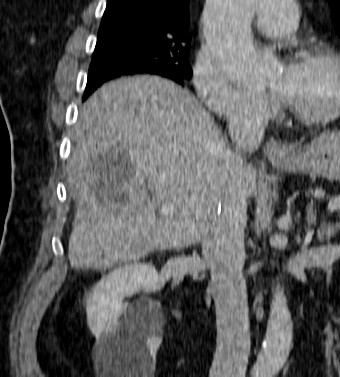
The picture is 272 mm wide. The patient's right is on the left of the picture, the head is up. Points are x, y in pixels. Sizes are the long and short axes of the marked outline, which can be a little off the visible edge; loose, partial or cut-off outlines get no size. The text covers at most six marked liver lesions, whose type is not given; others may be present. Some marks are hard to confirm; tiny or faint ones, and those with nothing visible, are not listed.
CT of the upper abdomen, coronal reconstruction, abdominal window (level 50, width 350 HU).
- Findings: Hypoattenuating mass in the right liver lobe, about 5.2 x 4.0 cm.
- Appearance: It measures about 30 HU against about 60 HU in the liver around it.
- Impression: Hypoattenuating mass in the right liver lobe, 5.2 cm on this plane.